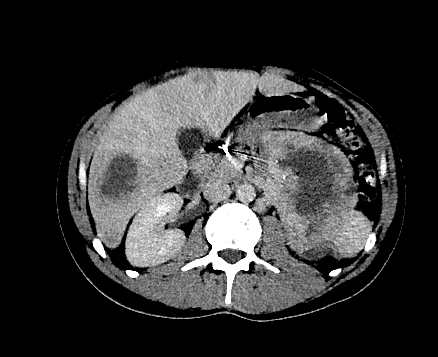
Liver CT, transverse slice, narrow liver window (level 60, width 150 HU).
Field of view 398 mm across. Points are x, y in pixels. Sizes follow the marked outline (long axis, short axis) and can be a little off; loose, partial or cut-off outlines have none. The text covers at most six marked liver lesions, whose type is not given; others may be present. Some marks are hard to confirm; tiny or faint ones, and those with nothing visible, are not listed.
Description: This slice shows an ovoid hypoattenuating mass lesion in the right liver lobe, about 45 x 32 mm. Its attenuation is about 35 HU; the adjacent liver is about 75 HU.
Conclusion: Ovoid hypoattenuating mass lesion in the right liver lobe, 4.5 cm on this slice.